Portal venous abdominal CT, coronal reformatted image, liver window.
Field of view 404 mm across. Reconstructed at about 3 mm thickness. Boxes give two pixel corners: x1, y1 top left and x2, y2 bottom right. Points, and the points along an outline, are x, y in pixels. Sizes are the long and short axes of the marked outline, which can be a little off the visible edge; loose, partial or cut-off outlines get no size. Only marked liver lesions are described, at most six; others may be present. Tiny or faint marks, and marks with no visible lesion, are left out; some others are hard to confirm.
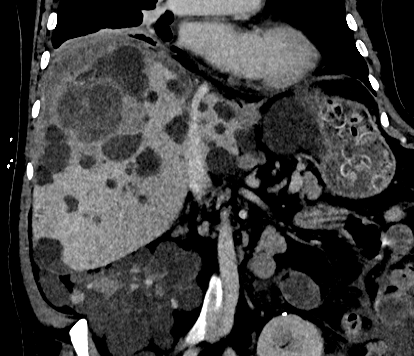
- Findings: This plane shows at least 15 marked areas, which belong to at least six liver lesions. (1a) Large hypoattenuating part in the right hepatic lobe, at (91, 110). (1b) Large lobulated hypoattenuating part in the left hepatic lobe, subcapsular, at (288, 127). (1c) 3.5 x 2.7 cm hypoattenuating part mainly in the right lobe, outline 146,147 151,148 159,156 160,165 158,170 154,174 144,177 140,176 134,171 128,173 127,172 127,167 135,161 135,156 138,153 144,150. (2) Rounded hypoattenuating focal lesion, 3.1 x 2.8 cm, in the right lobe, subcapsular, outline 44,238 57,240 58,242 61,243 59,261 51,262 50,264 39,264 36,262 36,259 34,256 35,244 36,242. (1d) Lobulated hypoattenuating part, in the liver, at (217, 158). (1e) Lobulated hypoattenuating part in the liver, at (182, 84).
- Appearance: Part 1a's attenuation is about 25 HU; the adjacent liver is about 65 HU. Its outline is notched, as when neighboring lesions touch.
- Impression: Multiple liver lesions in both lobes. All are hypoattenuating to the liver.